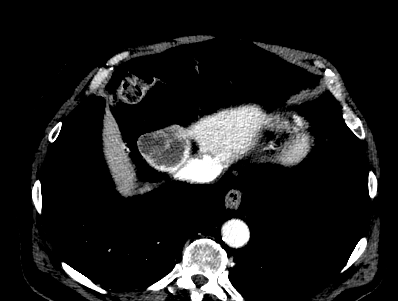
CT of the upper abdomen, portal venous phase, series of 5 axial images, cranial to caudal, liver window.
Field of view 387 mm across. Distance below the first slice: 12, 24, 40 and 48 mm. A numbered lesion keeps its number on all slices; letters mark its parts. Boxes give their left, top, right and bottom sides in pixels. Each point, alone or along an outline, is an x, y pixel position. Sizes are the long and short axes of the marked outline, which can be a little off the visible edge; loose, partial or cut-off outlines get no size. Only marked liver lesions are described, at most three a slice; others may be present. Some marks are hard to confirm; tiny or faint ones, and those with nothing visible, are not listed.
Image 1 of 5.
(1) Hypoattenuating, poorly enhancing lesion in the liver, abutting the liver capsule, about 4.7 x 3.7 cm. Its attenuation is about 55 HU; the adjacent liver is about 130 HU. It lies within left=138, top=129, right=185, bottom=166.
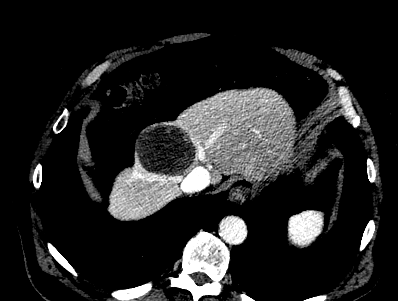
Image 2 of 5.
(1) There is a round hypoattenuating focal lesion in the liver, abutting the liver capsule, measuring about 6.0 x 5.3 cm. Its attenuation is about 20 HU; the adjacent liver is about 115 HU. It is well circumscribed. Its bounding box is left=136, top=125, right=195, bottom=175.
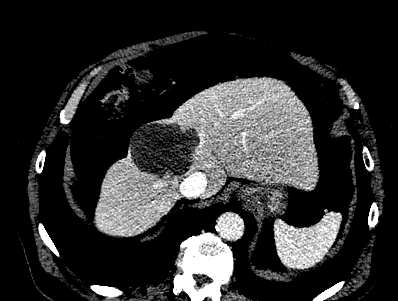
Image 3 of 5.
(1) This slice shows a hypoattenuating mass lesion in the liver, subcapsular, about 6.8 x 5.3 cm. It is hypoattenuating to the liver parenchyma by about 80 HU (25 versus 105 HU). It is well circumscribed. Location on the image: left=130, top=123, right=198, bottom=176.
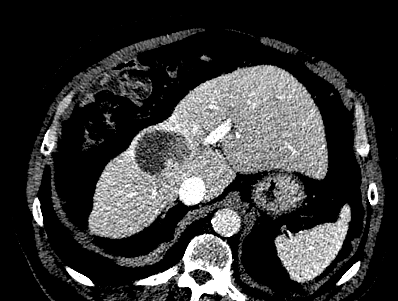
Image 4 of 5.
(1) A hypoattenuating, poorly enhancing mass lesion is seen in the liver; it measures about 5.4 x 4.3 cm on this slice. Its attenuation is about 45 HU; the adjacent liver is about 110 HU. It is well defined. It lies within left=135, top=130, right=189, bottom=174.
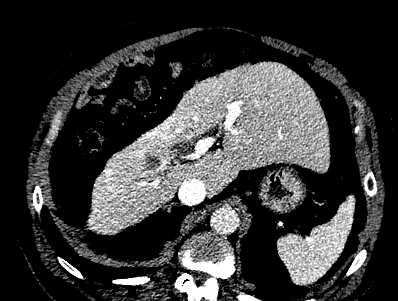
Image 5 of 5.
(1) There is a rounded poorly enhancing, hypoattenuating lesion in the liver. This slice passes near its lower end. Its attenuation is about 55 HU; the adjacent liver is about 110 HU. It lies at (152, 161).
Impression: One marked liver lesion is seen on these slices. It spans 67 mm transverse, 53 mm anteroposterior and 60 mm craniocaudal, volume about 110 mL.